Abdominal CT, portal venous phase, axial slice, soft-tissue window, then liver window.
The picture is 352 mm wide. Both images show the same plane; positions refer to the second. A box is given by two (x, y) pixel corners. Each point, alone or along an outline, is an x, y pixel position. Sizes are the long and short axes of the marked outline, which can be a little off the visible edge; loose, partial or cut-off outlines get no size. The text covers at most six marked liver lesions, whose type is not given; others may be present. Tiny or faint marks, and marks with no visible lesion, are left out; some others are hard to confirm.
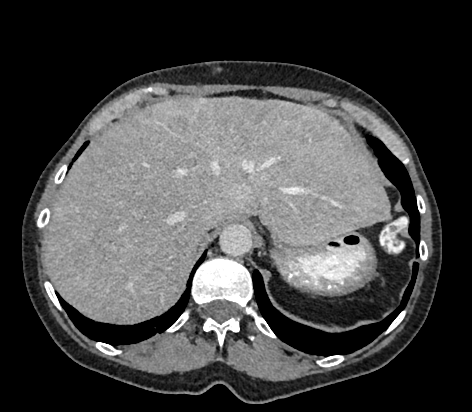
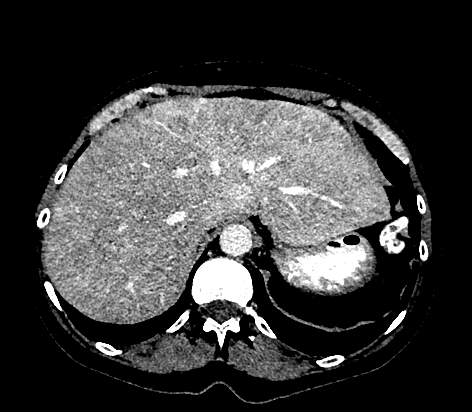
{"findings": "At least two marked liver lesions are seen on this slice. (1) Hypoattenuating lesion in the left lobe, at (179, 124). This slice passes near its upper end. (2) Hypoattenuating lesion in the left liver lobe, at (258, 115).", "appearance": "Lesion 1's attenuation is about 90 HU; the adjacent liver is about 110 HU.", "impression": "Multiple liver lesions in the left lobe."}